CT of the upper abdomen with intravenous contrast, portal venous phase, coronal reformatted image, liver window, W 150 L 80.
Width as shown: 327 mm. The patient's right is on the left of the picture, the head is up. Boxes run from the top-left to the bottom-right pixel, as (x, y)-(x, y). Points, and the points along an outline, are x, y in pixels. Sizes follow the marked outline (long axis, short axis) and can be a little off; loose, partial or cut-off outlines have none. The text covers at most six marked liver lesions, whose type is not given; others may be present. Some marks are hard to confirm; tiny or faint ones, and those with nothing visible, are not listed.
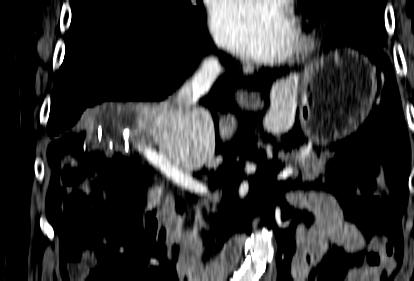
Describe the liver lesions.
There is a heterogeneous mass lesion in the liver, subcapsular.
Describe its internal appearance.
It contains markedly hyperattenuating material (over 500 HU) at (99, 130).
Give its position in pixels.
Position: (113, 121).